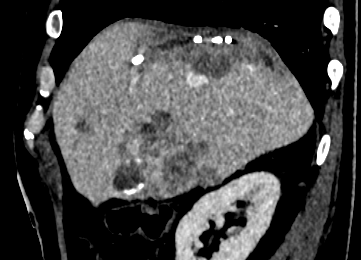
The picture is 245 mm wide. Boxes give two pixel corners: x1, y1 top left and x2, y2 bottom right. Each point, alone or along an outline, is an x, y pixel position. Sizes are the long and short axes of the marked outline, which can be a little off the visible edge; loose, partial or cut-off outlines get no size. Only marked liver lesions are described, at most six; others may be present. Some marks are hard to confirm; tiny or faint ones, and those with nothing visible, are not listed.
Abdominal CT, portal venous phase, sagittal reformatted image, narrow liver window (level 100, width 200 HU).
{"findings": "This plane shows three marked liver lesions. (1) Large lobulated hypoattenuating lesion mainly in the right lobe, subcapsular, at (156, 145). (2) Large hypoattenuating lesion in the right lobe, abutting the liver capsule, at (195, 46). (3) 10 by 10 mm round poorly enhancing, hypoattenuating focal lesion in the liver, within x1=76 y1=119 x2=89 y2=133.", "appearance": "Lesion 1's attenuation is about 80 HU; the adjacent liver is about 110 HU. It shows heterogeneous contrast enhancement, from about 45 to 120 HU. It could be a cluster of lesions or two adjacent lesions that have merged.", "impression": "Multiple liver lesions. All are hypoattenuating to the liver."}